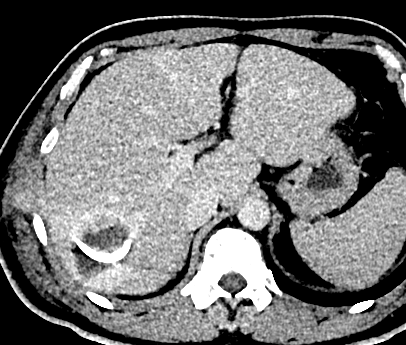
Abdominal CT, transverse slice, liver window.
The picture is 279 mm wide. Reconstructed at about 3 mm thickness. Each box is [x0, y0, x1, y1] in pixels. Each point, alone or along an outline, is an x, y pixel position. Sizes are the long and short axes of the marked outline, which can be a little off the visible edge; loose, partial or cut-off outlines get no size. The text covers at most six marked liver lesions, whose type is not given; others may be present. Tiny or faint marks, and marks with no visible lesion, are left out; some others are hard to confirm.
Findings: A heterogeneous lesion is seen in the right hepatic lobe, toward the back. It contains markedly hyperattenuating material (over 1000 HU) at (102, 257). Location on the image: (99, 245).
Summary: Heterogeneous lesion in the right hepatic lobe on this slice.